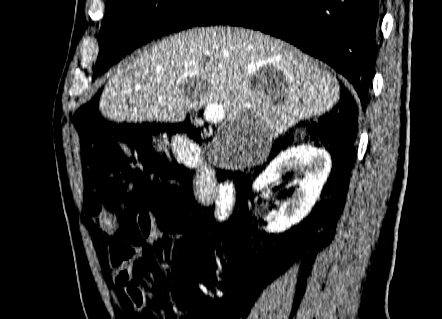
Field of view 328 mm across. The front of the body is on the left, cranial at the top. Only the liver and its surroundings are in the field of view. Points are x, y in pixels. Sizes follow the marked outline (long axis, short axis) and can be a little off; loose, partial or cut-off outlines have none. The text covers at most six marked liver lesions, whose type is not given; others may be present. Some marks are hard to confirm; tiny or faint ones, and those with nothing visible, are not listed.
Abdominal CT, portal venous phase, sagittal reformat, liver window, W 200 L 60.
Three marked liver lesions are seen on this plane. (1) 48 x 39 mm poorly enhancing, hypoattenuating lesion mostly in the right hepatic lobe, at (245, 141). (2) Round hypoattenuating, poorly enhancing lesion, 32 x 28 mm, in the right lobe, at (270, 83). (3) 24 x 21 mm hypoattenuating, poorly enhancing lesion in the liver, at (195, 89). Lesion 1 measures about 50 HU against about 85 HU in the liver around it.